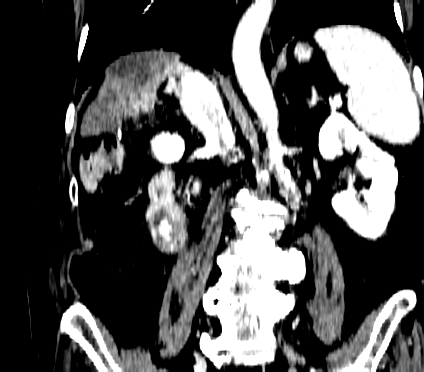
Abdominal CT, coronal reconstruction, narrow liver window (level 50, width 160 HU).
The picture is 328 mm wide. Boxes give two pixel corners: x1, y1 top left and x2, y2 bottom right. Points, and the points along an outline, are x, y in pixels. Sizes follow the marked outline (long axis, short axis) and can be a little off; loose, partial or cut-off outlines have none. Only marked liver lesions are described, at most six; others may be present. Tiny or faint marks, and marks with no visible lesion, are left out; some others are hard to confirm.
On this image: There is a hypoattenuating focal lesion in the liver. Its attenuation is about 20 HU; the adjacent liver is about 55 HU. It lies at (131, 69).
Summary: Hypoattenuating focal lesion in the liver on this plane.